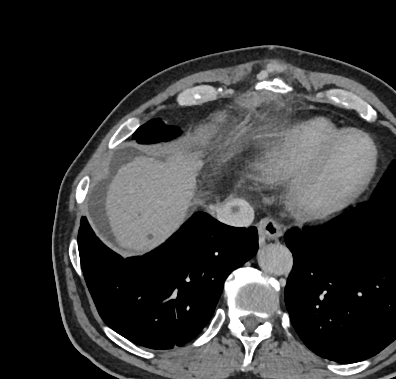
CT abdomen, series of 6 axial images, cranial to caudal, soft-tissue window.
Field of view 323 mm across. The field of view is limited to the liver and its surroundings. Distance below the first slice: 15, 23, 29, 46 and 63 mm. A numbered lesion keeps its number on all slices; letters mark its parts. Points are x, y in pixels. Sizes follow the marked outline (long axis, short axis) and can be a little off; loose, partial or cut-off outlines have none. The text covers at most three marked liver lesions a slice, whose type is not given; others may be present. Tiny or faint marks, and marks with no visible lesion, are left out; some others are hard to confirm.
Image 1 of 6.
(1) There is a hypoattenuating lesion in the liver, measuring about 4 mm. At this size it is too small to characterize. Location on the image: (149, 236).
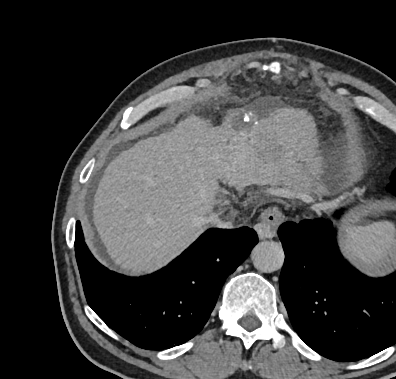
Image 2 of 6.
Two focal liver lesions are marked on this slice. (2) Hypoattenuating lesion, in the liver, at (270, 152). (3) Rounded hypoattenuating lesion, 19 by 16 mm, in the liver, at (239, 121). Lesion 2's attenuation is about 65 HU; the adjacent liver is about 85 HU.
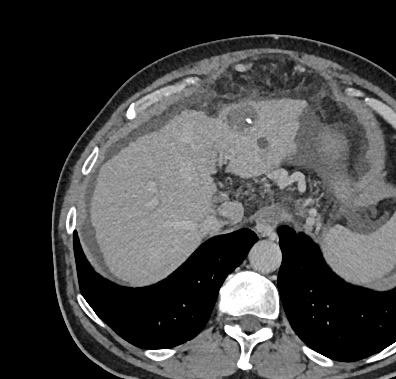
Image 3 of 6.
This slice shows two marked liver lesions. (3) Round heterogeneous lesion, 26 by 23 mm, in the liver, at (240, 119). (2) Hypoattenuating focal lesion in the liver, at (263, 143). This slice passes near its lower end. Lesion 3 is heterogeneous, ranging from about 15 to 185 HU. A markedly hyperattenuating focus of over 500 HU lies within it.
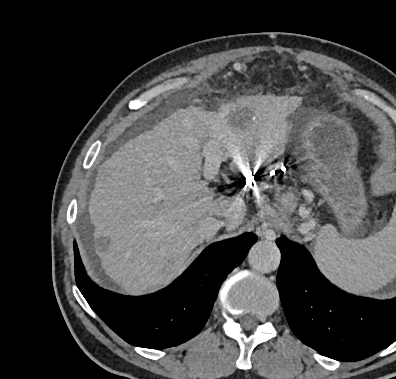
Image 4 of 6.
This slice shows at least two marked liver lesions. (3) Hypoattenuating lesion, 23 by 20 mm, in the liver, at (240, 119). (4) 14 by 13 mm rounded hypoattenuating lesion in the liver, at (102, 243). Lesion 3's attenuation is about 40 HU; the adjacent liver is about 85 HU.
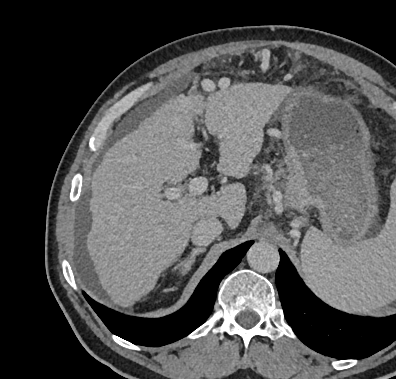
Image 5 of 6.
No liver lesion is outlined on this slice.
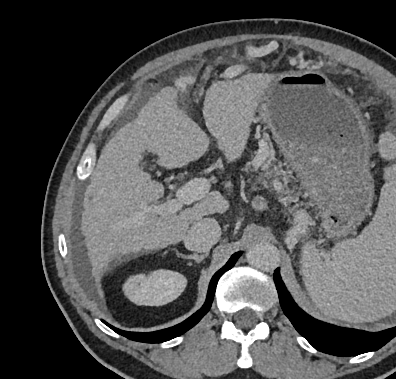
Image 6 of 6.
(5) This slice shows a hypoattenuating lesion in the liver, about 5 mm. At this size it is too small to characterize. It lies at (90, 198).
Summary: Five marked liver lesions are seen on these slices. The largest by volume is 2.5 x 2.4 x 2.4 cm in extent (transverse x anteroposterior x craniocaudal), about 7.2 mL.